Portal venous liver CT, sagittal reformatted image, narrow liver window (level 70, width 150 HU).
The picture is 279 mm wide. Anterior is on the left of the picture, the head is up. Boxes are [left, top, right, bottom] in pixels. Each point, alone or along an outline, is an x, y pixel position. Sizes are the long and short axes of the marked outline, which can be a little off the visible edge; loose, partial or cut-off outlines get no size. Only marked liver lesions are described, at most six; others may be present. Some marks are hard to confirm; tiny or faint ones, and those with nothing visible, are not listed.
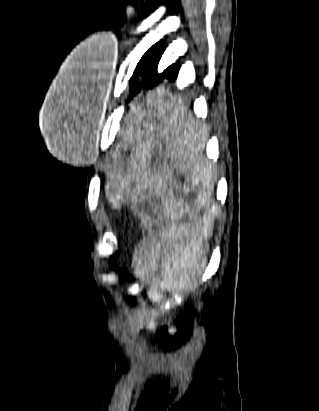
{"findings": "One marked liver lesion appears as two separate parts on this plane. (1a) Large hypoattenuating part in the right hepatic lobe, at (163, 162). (1b) Slightly hypoattenuating part in the right liver lobe, at (150, 206).", "appearance": "Part 1a measures about 65 HU against about 85 HU in the liver around it. It could be a cluster of lesions or two adjacent lesions that have merged."}